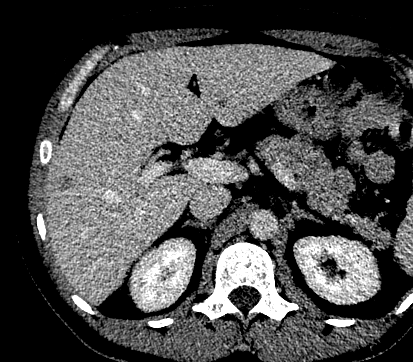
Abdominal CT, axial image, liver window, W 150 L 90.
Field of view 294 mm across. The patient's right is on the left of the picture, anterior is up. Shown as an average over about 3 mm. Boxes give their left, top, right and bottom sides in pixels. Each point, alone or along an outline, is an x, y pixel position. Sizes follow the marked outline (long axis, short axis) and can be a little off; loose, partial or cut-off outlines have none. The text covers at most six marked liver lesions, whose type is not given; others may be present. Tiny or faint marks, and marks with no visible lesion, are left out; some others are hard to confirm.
- Findings: This slice shows two marked liver lesions. (1) Rounded hypoattenuating lesion, 11 x 10 mm, in the right hepatic lobe, within left=58, top=176, right=72, bottom=190. (2) 7 mm hypoattenuating lesion in the left hepatic lobe, within left=217, top=98, right=226, bottom=106.
- Appearance: Lesion 1 is hypoattenuating to the liver parenchyma by about 25 HU (75 versus 100 HU).
- Impression: Multiple liver lesions in both lobes, up to 1.1 cm here.